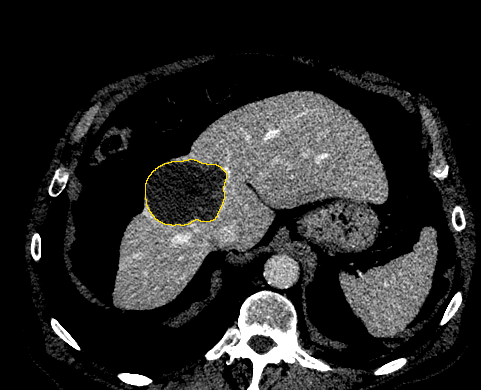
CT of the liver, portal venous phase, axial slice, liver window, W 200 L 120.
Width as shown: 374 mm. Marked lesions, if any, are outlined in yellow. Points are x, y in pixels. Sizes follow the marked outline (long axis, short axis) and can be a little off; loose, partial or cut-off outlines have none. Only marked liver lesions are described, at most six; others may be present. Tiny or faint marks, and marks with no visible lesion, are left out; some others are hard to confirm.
FINDINGS: There is a hypoattenuating mass lesion in the liver, subcapsular, measuring about 6.6 x 5.0 cm. It is hypoattenuating to the liver parenchyma by about 90 HU (40 versus 130 HU). Its margin is well defined.
IMPRESSION: Hypoattenuating mass lesion in the liver, 6.6 cm on this slice.